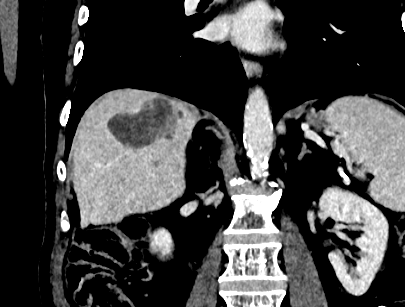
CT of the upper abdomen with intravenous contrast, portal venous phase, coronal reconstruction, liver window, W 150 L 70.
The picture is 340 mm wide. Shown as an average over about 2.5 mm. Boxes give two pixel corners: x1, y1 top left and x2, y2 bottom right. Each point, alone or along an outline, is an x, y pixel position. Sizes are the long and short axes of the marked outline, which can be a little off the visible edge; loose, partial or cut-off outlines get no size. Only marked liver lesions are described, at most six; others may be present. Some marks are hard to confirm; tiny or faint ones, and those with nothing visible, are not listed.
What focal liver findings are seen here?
A poorly enhancing, hypoattenuating lesion is seen in the right liver lobe; it measures about 6.3 x 3.5 cm on this plane.
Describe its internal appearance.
It measures about 40 HU against about 95 HU in the liver around it.
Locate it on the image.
Outline: 155,98 162,98 167,100 175,110 181,112 181,116 177,121 177,125 172,137 170,138 159,137 151,144 139,148 128,147 127,145 117,140 108,128 108,121 116,114 137,113 142,109 145,102.